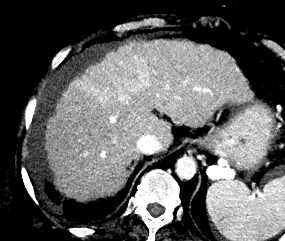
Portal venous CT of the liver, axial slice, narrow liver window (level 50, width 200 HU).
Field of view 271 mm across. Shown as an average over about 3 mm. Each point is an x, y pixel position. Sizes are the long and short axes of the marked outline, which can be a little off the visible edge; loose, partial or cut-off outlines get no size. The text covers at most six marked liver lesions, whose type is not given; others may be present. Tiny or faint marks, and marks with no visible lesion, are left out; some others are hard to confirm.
A slightly hyperattenuating lesion is seen in the liver; it measures about 7.2 x 4.7 cm on this slice. It measures about 100 HU against about 85 HU in the liver around it.